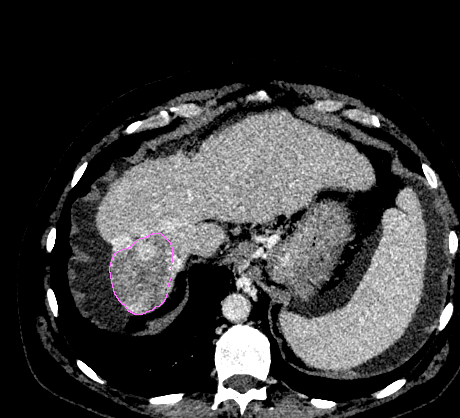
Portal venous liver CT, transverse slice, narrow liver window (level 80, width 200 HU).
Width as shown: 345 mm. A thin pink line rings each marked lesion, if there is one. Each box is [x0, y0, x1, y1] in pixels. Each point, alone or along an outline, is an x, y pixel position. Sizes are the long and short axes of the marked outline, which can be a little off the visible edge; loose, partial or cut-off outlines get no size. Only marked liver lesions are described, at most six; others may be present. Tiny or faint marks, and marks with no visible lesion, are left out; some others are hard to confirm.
Description: An oval hypoattenuating lesion is seen mainly in the right lobe, subcapsular; it measures about 62 x 46 mm on this slice. It is hypoattenuating to the liver parenchyma by about 30 HU (85 versus 115 HU). It shows heterogeneous contrast enhancement, from about 60 to 125 HU.
IMPRESSION: Oval hypoattenuating lesion, 6.2 cm, mainly in the right lobe.